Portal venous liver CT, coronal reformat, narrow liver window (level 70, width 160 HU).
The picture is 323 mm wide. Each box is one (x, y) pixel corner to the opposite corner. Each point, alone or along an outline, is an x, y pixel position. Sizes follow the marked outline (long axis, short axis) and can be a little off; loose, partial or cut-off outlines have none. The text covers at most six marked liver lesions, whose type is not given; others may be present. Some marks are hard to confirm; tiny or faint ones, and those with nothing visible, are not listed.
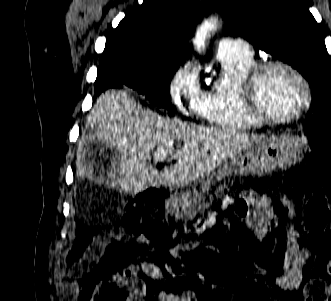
On this image: This plane shows two marked liver lesions. (1) Poorly enhancing, hypoattenuating lesion, 58 by 38 mm, in the right hepatic lobe, outline 87,127 96,127 97,137 105,139 106,141 110,141 116,147 118,147 121,154 121,159 119,162 120,173 118,177 110,179 109,181 101,181 87,171 81,159 83,143 86,138 85,131. (2) Rounded hypoattenuating focal lesion, 11 by 10 mm, in the liver, outline 175,139 180,139 182,141 183,144 180,147 180,149 175,149 175,147 173,146 173,143. Lesion 1 measures about 35 HU against about 80 HU in the liver around it.
IMPRESSION: Multiple liver lesions, up to 5.8 cm here.